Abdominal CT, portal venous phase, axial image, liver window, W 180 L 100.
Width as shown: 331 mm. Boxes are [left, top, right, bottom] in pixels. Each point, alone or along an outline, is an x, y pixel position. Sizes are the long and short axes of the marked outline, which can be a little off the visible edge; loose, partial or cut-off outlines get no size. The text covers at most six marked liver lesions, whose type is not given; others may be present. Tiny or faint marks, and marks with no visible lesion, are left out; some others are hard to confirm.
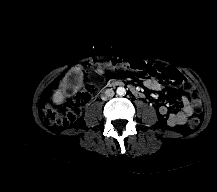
Findings: Hypoattenuating lesion in the right liver lobe. This slice passes near its lower end. It measures about 55 HU against about 80 HU in the liver around it. It lies at (73, 78).
Conclusion: Hypoattenuating lesion in the right liver lobe on this slice.